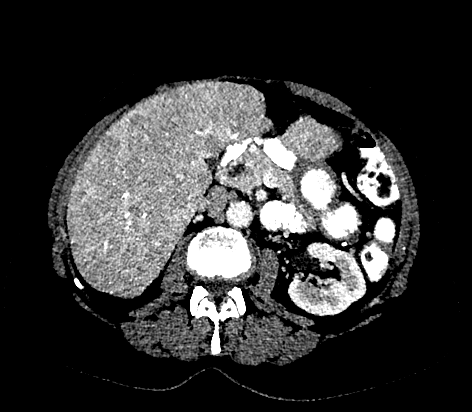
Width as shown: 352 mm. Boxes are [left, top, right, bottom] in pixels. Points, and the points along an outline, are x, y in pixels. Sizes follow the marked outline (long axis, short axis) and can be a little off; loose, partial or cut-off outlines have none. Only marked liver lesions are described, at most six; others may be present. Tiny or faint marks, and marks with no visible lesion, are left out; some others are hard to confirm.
Liver CT, portal venous phase, axial slice, narrow liver window (level 80, width 160 HU).
FINDINGS: This slice shows at least three marked liver lesions. (1) Mildly hypoattenuating lesion in the right lobe, toward the front, at (109, 145). It is larger on the slices below. (2) Hypoattenuating lesion in the left lobe, at (212, 144). (3) Faintly hypoattenuating lesion in the liver, at (137, 121). Lesion 1 is hypoattenuating to the liver parenchyma by about 15 HU (90 versus 105 HU).
Summary: Multiple liver lesions in both lobes. All are hypoattenuating to the liver.